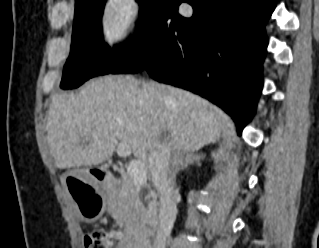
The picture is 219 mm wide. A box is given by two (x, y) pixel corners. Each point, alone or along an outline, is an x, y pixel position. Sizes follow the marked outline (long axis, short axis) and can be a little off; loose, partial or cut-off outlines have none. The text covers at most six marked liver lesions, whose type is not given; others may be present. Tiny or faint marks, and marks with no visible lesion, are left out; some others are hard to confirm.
Liver CT, portal venous phase, sagittal reformatted image, soft-tissue window, W 360 L 60.
Description: This plane shows two marked liver lesions. (1) 1.1 x 1.1 cm rounded hypoattenuating focal lesion in the liver, within (157, 128)-(172, 143). (2) Hypoattenuating lesion, 0.3 cm, in the liver, within (138, 85)-(141, 88). At this size, lesion 2 is too small to characterize. Lesion 1 measures about 40 HU against about 90 HU in the liver around it.
Summary: Two liver lesions, the largest 1.1 cm on this plane.